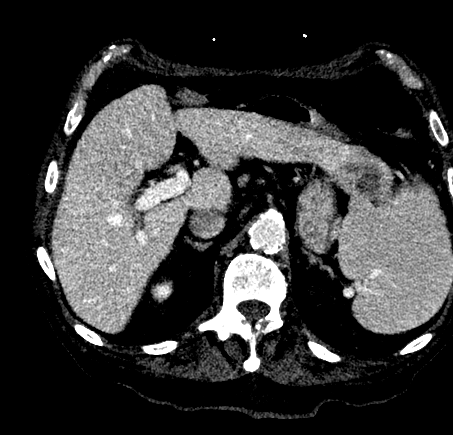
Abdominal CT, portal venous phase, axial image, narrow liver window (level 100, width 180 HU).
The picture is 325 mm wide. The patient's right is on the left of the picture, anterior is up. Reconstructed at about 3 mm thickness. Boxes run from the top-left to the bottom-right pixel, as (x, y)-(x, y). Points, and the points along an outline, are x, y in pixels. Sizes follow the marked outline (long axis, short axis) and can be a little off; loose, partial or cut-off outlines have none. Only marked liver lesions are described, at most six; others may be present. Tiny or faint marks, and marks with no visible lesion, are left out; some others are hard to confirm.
Findings: Hypoattenuating mass in the left liver lobe. This slice passes near its lower end. It is hypoattenuating to the liver parenchyma by about 25 HU (90 versus 115 HU). It shows heterogeneous contrast enhancement, from about 55 to 120 HU. It lies at (367, 177).
Summary: Hypoattenuating mass in the left liver lobe.